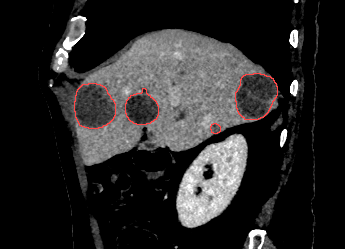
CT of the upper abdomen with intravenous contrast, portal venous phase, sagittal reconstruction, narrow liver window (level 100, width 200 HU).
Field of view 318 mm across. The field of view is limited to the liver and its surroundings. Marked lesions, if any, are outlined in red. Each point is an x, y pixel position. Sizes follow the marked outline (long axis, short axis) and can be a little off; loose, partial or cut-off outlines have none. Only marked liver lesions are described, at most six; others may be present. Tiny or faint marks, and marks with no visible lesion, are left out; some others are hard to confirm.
FINDINGS: Four focal liver lesions are marked on this plane. (1) 44 x 35 mm poorly enhancing, hypoattenuating lesion in the right liver lobe, posteriorly, subcapsular, at (256, 93). (2) 42 x 37 mm rounded hypoattenuating, poorly enhancing mass mostly in the right hepatic lobe, at (94, 108). (3) 32 x 30 mm hypoattenuating lesion in the right hepatic lobe, at (141, 109). (4) 8 mm hypoattenuating lesion in the right lobe, subcapsular, at (215, 128). Lesion 1's attenuation is about 40 HU; the adjacent liver is about 95 HU.
Summary: Multiple liver lesions in the right lobe, up to 4.4 cm here. All are hypoattenuating to the liver.